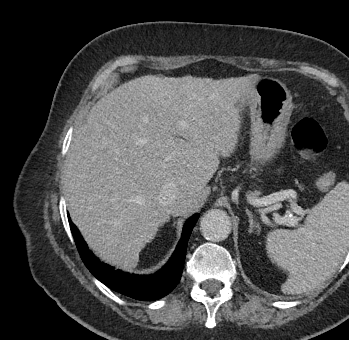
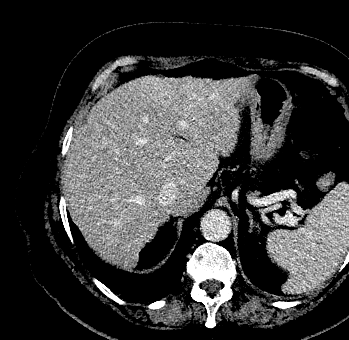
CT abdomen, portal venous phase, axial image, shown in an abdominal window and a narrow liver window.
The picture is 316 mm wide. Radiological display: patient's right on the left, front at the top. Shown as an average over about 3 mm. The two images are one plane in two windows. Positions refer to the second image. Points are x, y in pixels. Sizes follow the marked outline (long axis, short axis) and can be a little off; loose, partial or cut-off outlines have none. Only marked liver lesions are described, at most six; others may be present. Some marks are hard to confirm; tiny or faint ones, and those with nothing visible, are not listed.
On this image: Hypoattenuating focal lesion in the right lobe, anteriorly. Position: (82, 119).
Conclusion: Hypoattenuating focal lesion in the right lobe on this slice.